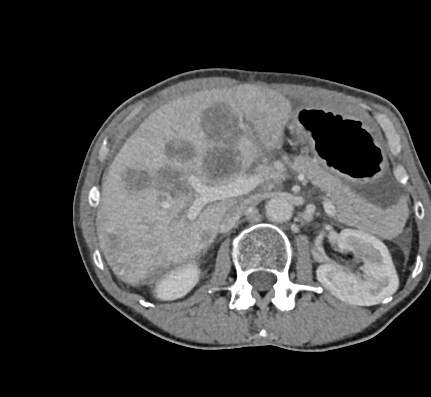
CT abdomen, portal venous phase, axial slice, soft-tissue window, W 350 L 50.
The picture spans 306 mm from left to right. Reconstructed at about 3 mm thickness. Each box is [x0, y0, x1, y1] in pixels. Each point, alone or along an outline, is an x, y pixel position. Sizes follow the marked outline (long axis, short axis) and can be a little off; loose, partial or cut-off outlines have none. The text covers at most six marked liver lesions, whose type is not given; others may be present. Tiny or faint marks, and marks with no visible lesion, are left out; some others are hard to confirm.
On this image: At least three marked liver lesions are seen on this slice. (1) Hypoattenuating, poorly enhancing lesion, 9.5 x 5.1 cm overall, in the liver, within [122, 102, 244, 197]. (2) Round hypoattenuating focal lesion, 1.1 x 1.0 cm, in the right lobe, within [105, 234, 118, 248]. (3) Hypoattenuating focal lesion, 0.8 cm, in the liver, within [202, 232, 211, 241]. Lesion 1 measures about 45 HU against about 95 HU in the liver around it. It may consist of adjoining lesions.
Conclusion: Multiple liver lesions in both lobes, up to 9.5 cm here. All are hypoattenuating to the liver.